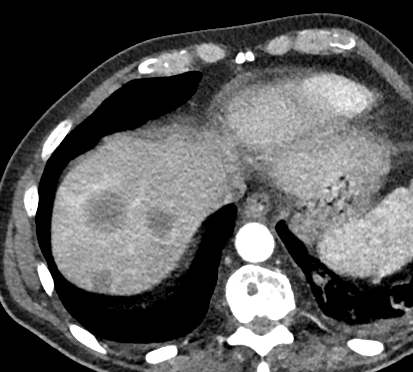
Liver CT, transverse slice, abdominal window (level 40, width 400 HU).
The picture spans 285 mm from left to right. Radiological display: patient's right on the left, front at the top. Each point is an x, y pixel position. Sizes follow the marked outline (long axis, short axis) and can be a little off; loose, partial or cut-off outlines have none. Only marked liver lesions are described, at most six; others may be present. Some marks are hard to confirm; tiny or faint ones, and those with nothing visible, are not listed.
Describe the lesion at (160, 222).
Hypoattenuating lesion in the right lobe, about 21 x 21 mm. Its attenuation is about 40 HU; the adjacent liver is about 100 HU.
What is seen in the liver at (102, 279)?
Hypoattenuating lesion in the right liver lobe, toward the back, about 14 x 12 mm. It is hypoattenuating to the liver parenchyma by about 55 HU (40 versus 95 HU).
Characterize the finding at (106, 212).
Round hypoattenuating lesion in the right hepatic lobe, about 31 x 28 mm. Its attenuation is about 55 HU; the adjacent liver is about 115 HU.